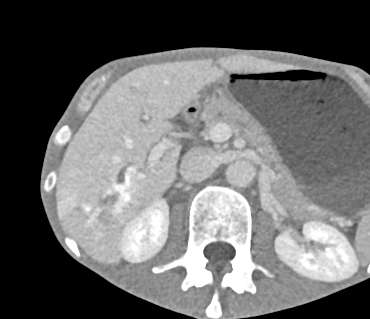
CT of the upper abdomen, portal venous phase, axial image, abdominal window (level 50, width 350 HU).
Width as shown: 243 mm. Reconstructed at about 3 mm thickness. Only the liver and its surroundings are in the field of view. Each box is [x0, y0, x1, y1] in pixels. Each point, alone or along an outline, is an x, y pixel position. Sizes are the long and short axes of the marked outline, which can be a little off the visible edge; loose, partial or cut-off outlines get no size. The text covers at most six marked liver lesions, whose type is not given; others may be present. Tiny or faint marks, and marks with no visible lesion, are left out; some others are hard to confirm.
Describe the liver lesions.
There is a heterogeneous lesion in the right hepatic lobe.
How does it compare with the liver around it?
It is heterogeneous, ranging from about 80 to 215 HU.
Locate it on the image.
Location on the image: (114, 199).